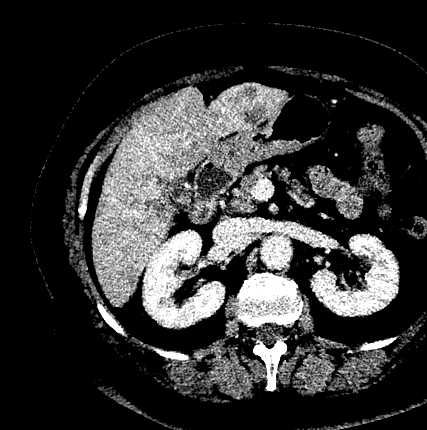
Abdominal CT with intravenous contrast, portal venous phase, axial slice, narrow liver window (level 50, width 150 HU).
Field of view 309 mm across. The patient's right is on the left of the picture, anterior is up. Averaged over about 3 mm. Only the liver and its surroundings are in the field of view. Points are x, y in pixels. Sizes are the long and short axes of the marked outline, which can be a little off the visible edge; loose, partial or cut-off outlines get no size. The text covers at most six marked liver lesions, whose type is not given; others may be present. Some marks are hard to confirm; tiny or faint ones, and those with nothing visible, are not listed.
- Findings: This slice shows two marked liver lesions. (1) Hypoattenuating lesion, in the right hepatic lobe, at (161, 207). (2) Hypoattenuating focal lesion, in the left liver lobe, at (252, 116).
- Appearance: Lesion 1 measures about 50 HU against about 75 HU in the liver around it.
- Impression: Multiple liver lesions in both lobes.